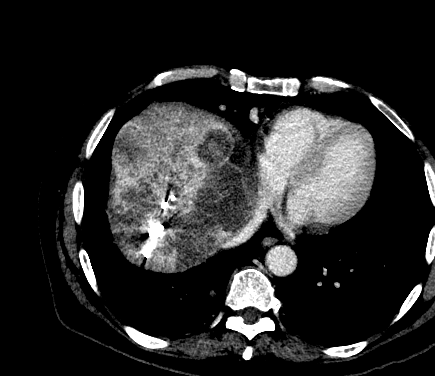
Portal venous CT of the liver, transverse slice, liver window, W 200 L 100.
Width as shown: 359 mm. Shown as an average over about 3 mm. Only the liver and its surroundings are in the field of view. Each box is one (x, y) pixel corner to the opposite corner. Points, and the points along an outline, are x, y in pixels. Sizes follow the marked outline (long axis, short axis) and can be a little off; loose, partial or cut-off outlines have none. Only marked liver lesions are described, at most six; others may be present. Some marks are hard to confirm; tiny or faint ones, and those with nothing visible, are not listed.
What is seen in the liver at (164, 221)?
Large heterogeneous mass in the liver, abutting the liver capsule. It is heterogeneous, ranging from about 20 to 165 HU. A markedly hyperattenuating focus of over 1000 HU lies within it at (156, 230).
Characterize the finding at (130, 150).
Hypoattenuating lesion mostly in the right hepatic lobe, subcapsular. It measures about 80 HU against about 110 HU in the liver around it.